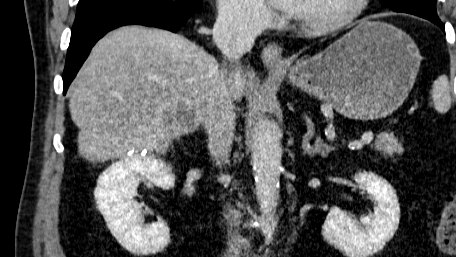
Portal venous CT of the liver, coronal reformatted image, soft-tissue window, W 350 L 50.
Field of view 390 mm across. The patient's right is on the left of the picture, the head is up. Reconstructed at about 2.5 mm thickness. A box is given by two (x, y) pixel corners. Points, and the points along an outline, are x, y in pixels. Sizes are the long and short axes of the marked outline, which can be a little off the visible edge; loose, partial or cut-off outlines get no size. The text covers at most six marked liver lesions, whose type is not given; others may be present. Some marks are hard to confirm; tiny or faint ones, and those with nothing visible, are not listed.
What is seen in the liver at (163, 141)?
Hypoattenuating lesion in the right liver lobe.
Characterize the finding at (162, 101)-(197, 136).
Round hypoattenuating lesion in the right hepatic lobe, abutting the liver capsule, about 32 by 30 mm. Its attenuation is about 50 HU; the adjacent liver is about 85 HU. It is partially enhancing, ranging from about 20 to 90 HU.